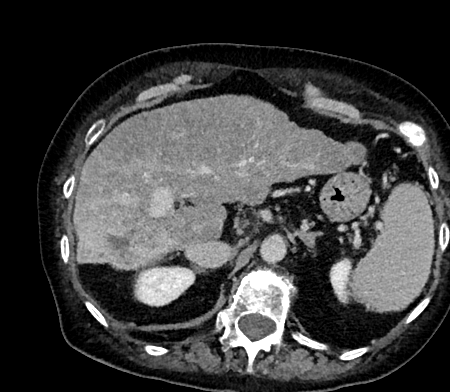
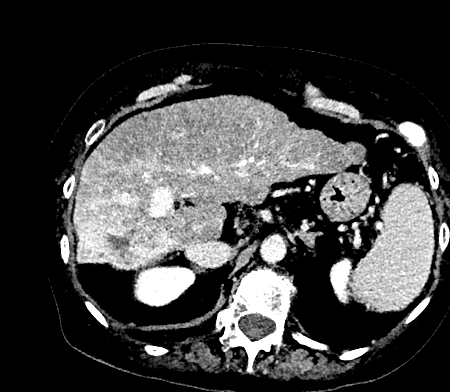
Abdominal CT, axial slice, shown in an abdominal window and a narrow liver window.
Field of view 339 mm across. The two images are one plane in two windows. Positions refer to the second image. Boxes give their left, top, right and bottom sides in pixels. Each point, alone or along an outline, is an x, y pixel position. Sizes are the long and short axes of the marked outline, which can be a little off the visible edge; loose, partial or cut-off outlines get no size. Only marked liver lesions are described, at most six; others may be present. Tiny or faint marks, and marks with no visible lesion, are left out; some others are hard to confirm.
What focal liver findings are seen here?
A lobulated hypoattenuating lesion is seen in the right lobe.
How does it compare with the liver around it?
Its attenuation is about 50 HU; the adjacent liver is about 100 HU. It could be a cluster of lesions or two adjacent lesions that have merged.
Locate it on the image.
It lies at (118, 243).